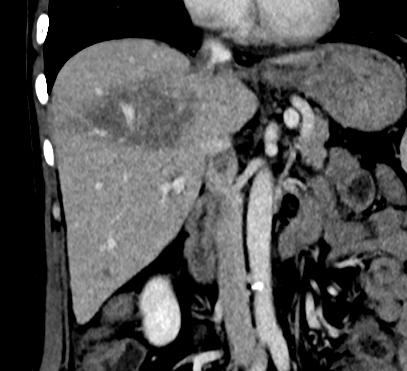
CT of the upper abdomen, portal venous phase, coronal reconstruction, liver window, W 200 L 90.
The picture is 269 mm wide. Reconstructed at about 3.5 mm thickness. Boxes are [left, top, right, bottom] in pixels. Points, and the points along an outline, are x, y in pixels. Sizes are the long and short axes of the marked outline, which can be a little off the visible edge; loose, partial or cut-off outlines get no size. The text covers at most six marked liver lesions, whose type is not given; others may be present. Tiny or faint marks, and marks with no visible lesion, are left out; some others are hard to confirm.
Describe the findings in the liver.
Two focal liver lesions are marked on this plane. (1) Ovoid hypoattenuating lesion, 85 by 49 mm, in the right lobe, within [69, 76, 194, 149]. (2) Hypoattenuating focal lesion, 6 mm, in the right lobe, within [103, 270, 110, 276]. Lesion 2 is too small to characterize.
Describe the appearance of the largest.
Lesion 1's attenuation is about 70 HU; the adjacent liver is about 100 HU.